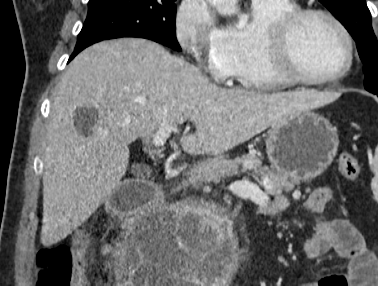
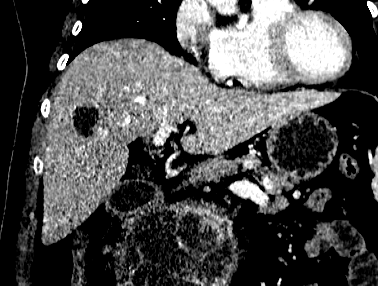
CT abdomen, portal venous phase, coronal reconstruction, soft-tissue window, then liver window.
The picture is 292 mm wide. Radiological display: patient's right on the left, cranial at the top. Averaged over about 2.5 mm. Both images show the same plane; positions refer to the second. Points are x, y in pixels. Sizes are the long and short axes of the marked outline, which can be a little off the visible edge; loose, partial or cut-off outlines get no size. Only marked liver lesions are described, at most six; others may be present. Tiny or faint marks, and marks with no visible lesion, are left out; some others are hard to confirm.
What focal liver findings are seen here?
This plane shows an ovoid hypoattenuating lesion in the right liver lobe, about 2.5 x 1.9 cm.
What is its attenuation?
It measures about 0 HU against about 85 HU in the liver around it. Its margin is well defined.